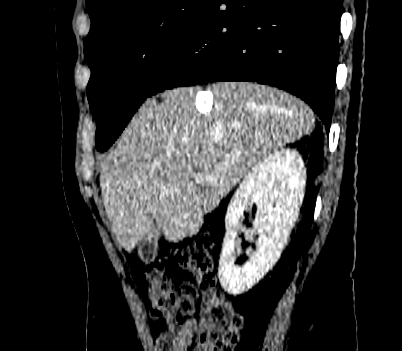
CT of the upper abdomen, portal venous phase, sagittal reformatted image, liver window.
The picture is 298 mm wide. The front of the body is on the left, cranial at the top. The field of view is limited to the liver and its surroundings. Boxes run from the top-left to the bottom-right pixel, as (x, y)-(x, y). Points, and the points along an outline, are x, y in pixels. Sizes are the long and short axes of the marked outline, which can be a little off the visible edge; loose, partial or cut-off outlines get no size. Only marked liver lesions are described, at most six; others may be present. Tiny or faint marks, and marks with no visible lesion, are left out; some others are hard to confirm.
- Findings: Two focal liver lesions are marked on this plane. (1) 18 x 13 mm ovoid markedly hyperattenuating lesion in the right lobe, outline (200, 89) (206, 89) (206, 91) (210, 92) (211, 94) (212, 107) (211, 110) (209, 110) (208, 112) (199, 112) (198, 110) (196, 110) (195, 97) (196, 92) (199, 92). (2) 6 mm hypoattenuating lesion in the right lobe, abutting the liver capsule, outline (156, 97) (162, 97) (162, 102) (156, 102). Lesion 2 is too small to characterize.
- Appearance: Lesion 1 contains markedly hyperattenuating material (over 300 HU) at (203, 95).
- Impression: Two liver lesions in the right lobe, the largest 1.8 cm on this plane.